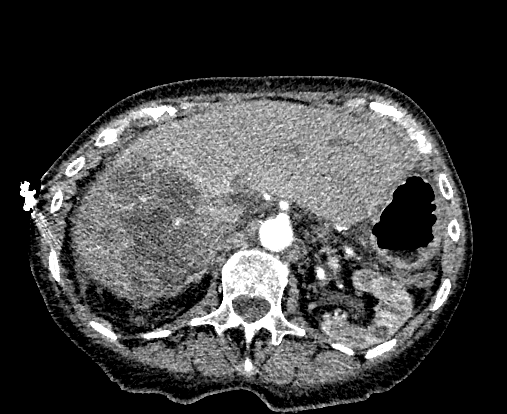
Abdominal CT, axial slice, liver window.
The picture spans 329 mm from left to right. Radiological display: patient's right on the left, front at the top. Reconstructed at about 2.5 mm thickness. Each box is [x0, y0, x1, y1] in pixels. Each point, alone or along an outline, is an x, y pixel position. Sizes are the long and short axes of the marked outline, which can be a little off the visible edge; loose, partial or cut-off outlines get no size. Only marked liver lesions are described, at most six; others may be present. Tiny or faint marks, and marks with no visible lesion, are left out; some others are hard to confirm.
This slice shows at least two marked liver lesions. (1) Large lobulated lesion mainly in the right lobe, at (159, 220). (2) Lesion in the liver, at (239, 184). Lesion 1's outline is notched, as when neighboring lesions touch.